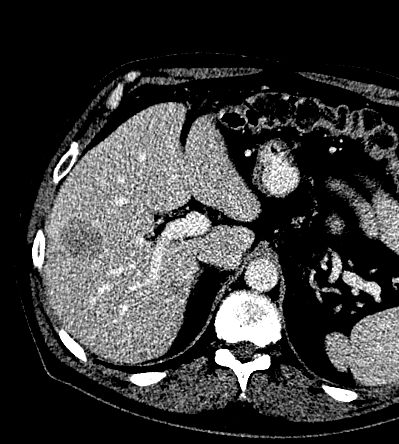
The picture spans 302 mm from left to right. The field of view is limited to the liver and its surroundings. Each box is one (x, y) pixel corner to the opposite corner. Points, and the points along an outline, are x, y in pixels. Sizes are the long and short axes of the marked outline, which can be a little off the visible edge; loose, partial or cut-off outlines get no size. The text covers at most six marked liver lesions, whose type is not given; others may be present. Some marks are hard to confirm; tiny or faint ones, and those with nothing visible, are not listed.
CT of the upper abdomen, portal venous phase, transverse slice, narrow liver window (level 80, width 160 HU).
Two focal liver lesions are marked on this slice. (1) 34 x 28 mm hypoattenuating mass lesion in the right hepatic lobe, outline 72,219 86,220 99,232 101,236 101,246 100,251 96,255 92,257 81,258 72,255 65,248 60,238 60,232 62,228. (2) Hypoattenuating lesion, in the right liver lobe, at (175, 288). Lesion 1's attenuation is about 75 HU; the adjacent liver is about 100 HU.